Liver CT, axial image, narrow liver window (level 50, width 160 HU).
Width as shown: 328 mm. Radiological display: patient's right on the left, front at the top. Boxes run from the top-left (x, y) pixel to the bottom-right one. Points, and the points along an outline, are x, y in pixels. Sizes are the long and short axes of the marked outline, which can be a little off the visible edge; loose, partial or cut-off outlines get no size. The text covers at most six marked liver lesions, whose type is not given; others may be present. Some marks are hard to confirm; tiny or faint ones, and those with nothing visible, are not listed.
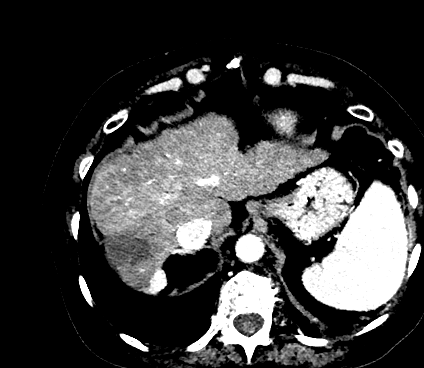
{"findings": "Two focal liver lesions are marked on this slice. (1) 29 x 19 mm oval hypoattenuating lesion in the liver, outline 121,237 131,237 143,240 148,246 148,253 146,257 136,261 131,261 128,259 121,260 116,257 112,251 112,243 116,238. (2) Hyperattenuating focal lesion, 17 x 10 mm, in the liver, outline 156,273 163,274 164,283 157,292 154,293 153,288 150,284 152,279 156,276.", "appearance": "Lesion 1 measures about 25 HU against about 55 HU in the liver around it.", "impression": "Multiple liver lesions, up to 2.9 cm here."}